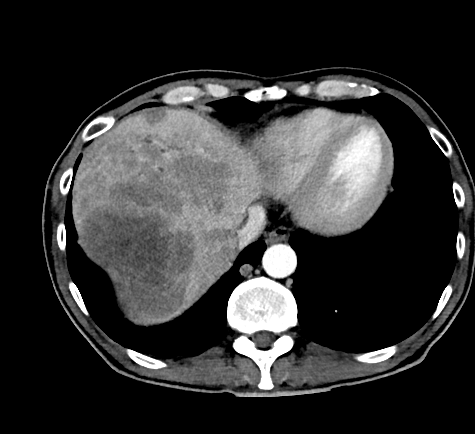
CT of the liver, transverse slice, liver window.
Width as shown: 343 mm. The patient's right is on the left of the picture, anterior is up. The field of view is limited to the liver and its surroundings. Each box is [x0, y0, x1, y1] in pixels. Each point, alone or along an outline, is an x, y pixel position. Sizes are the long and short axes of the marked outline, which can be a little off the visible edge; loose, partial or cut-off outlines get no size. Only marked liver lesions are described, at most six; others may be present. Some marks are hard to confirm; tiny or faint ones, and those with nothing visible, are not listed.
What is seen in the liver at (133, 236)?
Large hypoattenuating mass lesion mainly in the right lobe. It is hypoattenuating to the liver parenchyma by about 30 HU (55 versus 85 HU). Its outline is notched, as when neighboring lesions touch.
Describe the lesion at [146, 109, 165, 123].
Oval hypoattenuating lesion in the liver, subcapsular, about 14 x 11 mm. It measures about 65 HU against about 95 HU in the liver around it.
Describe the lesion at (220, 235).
Hypoattenuating lesion in the liver. It measures about 65 HU against about 85 HU in the liver around it.